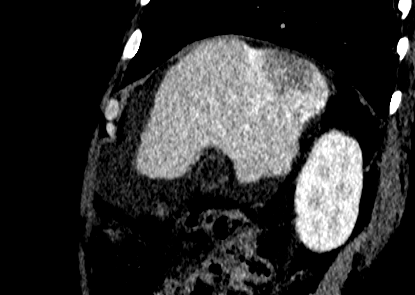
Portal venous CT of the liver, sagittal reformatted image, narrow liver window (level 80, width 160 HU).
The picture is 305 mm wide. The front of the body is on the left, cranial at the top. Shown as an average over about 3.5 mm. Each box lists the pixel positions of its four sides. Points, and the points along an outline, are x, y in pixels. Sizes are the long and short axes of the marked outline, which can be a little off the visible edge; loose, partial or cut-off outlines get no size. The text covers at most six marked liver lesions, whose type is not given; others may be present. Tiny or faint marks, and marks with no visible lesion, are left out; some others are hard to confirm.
- Findings: There is a hypoattenuating lesion in the right liver lobe, toward the back, subcapsular.
- Appearance: Its attenuation is about 85 HU; the adjacent liver is about 120 HU. It shows heterogeneous contrast enhancement, from about 55 to 130 HU.
- Position: It lies at (283, 68).
- Impression: Hypoattenuating lesion in the right liver lobe.